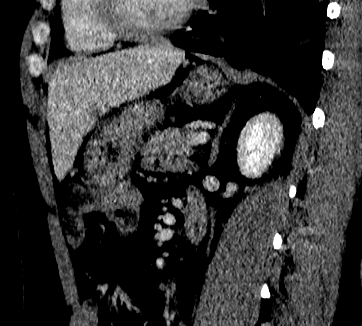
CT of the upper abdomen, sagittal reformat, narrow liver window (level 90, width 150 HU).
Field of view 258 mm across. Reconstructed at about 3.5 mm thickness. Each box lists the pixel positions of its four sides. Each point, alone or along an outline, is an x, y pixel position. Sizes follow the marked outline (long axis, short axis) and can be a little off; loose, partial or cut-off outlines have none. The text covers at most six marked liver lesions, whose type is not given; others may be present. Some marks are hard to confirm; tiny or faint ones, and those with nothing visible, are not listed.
Findings: There is a hypoattenuating lesion in the left hepatic lobe. It is hypoattenuating to the liver parenchyma by about 30 HU (70 versus 100 HU). It lies at (95, 112).
Conclusion: Hypoattenuating lesion in the left hepatic lobe.